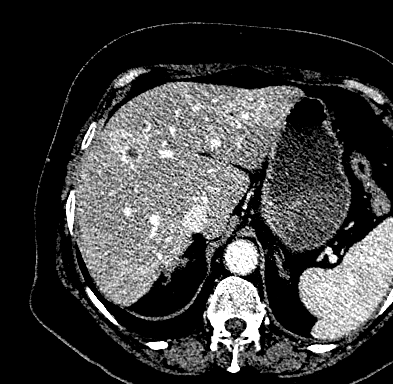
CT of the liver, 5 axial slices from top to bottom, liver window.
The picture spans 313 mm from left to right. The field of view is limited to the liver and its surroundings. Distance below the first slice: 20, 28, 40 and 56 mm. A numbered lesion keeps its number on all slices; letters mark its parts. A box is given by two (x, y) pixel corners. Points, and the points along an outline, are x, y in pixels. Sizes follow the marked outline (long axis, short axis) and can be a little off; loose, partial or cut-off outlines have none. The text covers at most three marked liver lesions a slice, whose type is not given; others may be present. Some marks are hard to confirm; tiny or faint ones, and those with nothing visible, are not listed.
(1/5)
This slice shows two marked areas that join into one lesion outside it. (1a) 10 x 9 mm hypoattenuating part in the liver, within (126, 147)-(137, 157). (1b) Hypoattenuating part in the liver, at (123, 141). Part 1a measures about 30 HU against about 85 HU in the liver around it. It is well circumscribed.
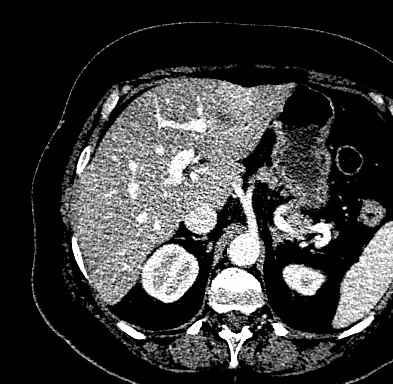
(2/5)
(2) There is a hypoattenuating lesion in the left lobe, measuring about 14 x 12 mm. Its attenuation is about 45 HU; the adjacent liver is about 80 HU. It lies within (217, 110)-(232, 125).
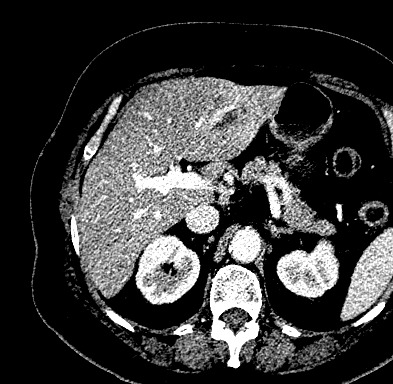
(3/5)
This slice shows two marked liver lesions. (2) Lesion, in the left hepatic lobe, at (225, 117). (3) Hypoattenuating focal lesion in the left lobe, at (243, 110).
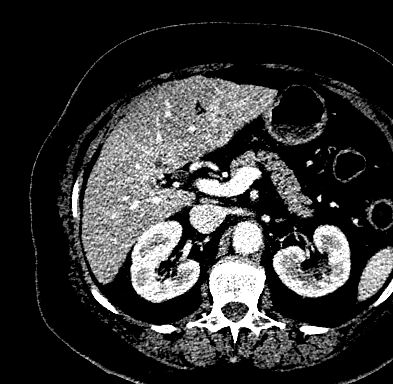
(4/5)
(4) This slice shows a hypoattenuating focal lesion in the liver. This slice passes near its upper end. Position: (159, 163).
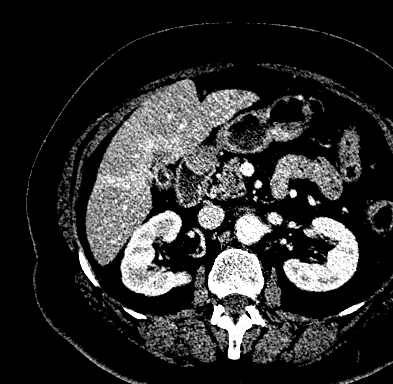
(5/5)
(4) Round hypoattenuating lesion in the liver, about 13 x 12 mm. Its attenuation is about 50 HU; the adjacent liver is about 90 HU. Position: (154, 150)-(169, 164).
Summary: These slices show four marked liver lesions.